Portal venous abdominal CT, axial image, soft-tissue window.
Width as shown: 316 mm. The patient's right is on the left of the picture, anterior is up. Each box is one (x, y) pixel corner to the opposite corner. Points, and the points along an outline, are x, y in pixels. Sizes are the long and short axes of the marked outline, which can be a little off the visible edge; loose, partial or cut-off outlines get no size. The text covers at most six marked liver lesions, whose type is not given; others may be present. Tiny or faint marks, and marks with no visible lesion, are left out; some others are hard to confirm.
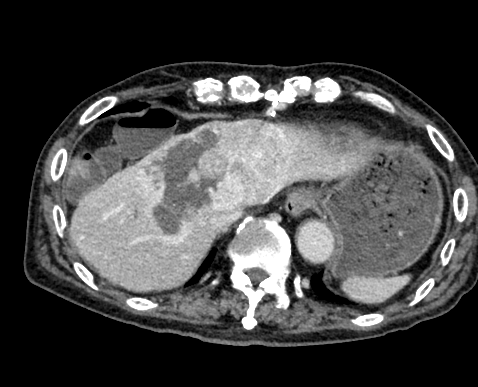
Description: A large lobulated mass with heterogeneous enhancement is seen in the liver. It is partially enhancing, ranging from about 25 to 175 HU. It could be a cluster of lesions or two adjacent lesions that have merged. It lies at (244, 163).
Impression: Large lobulated mass with heterogeneous enhancement in the liver.